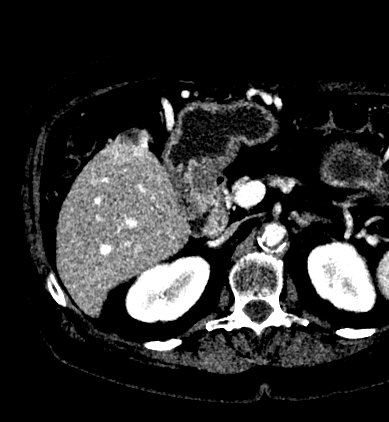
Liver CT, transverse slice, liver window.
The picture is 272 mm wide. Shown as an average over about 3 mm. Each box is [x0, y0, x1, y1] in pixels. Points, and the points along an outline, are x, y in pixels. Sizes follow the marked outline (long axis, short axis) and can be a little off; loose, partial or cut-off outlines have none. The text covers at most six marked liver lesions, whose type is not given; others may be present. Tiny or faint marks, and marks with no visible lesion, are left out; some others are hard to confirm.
A hypoattenuating lesion is seen in the right lobe, anteriorly, subcapsular. Its attenuation is about 50 HU; the adjacent liver is about 120 HU. It lies at (132, 137).